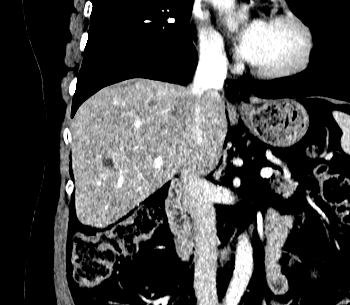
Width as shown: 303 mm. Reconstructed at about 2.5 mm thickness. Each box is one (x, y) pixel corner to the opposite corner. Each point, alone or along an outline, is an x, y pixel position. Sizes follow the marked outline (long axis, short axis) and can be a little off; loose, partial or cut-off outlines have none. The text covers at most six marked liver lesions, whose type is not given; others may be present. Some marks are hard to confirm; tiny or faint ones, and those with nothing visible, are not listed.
Liver CT with intravenous contrast, portal venous phase, coronal reformatted image, narrow liver window (level 60, width 150 HU).
Description: This plane shows an oval hypoattenuating focal lesion in the right lobe, about 10 by 8 mm. Its attenuation is about 30 HU; the adjacent liver is about 85 HU. Its margin is well defined. Its outline runs through 103,158 110,158 112,161 111,167 108,167 107,165 103,163.
Impression: Oval hypoattenuating focal lesion, 1.0 cm, in the right lobe.